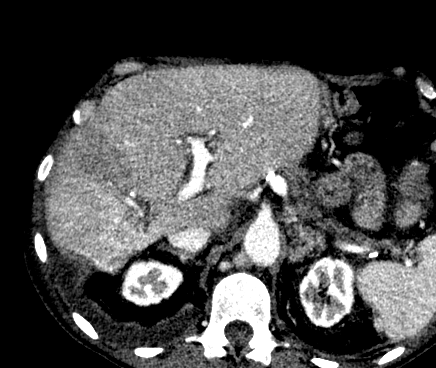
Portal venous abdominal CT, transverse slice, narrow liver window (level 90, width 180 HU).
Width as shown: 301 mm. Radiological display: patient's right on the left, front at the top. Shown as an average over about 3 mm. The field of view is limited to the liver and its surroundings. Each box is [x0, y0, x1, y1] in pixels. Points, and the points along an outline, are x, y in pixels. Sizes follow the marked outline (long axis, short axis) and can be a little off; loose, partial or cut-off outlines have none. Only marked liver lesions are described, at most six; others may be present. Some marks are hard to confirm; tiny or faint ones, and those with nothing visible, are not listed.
On this image: There is a slightly hypoattenuating mass in the right liver lobe. It is hypoattenuating to the liver parenchyma by about 15 HU (85 versus 100 HU). It lies at (96, 157).
IMPRESSION: Slightly hypoattenuating mass in the right liver lobe.